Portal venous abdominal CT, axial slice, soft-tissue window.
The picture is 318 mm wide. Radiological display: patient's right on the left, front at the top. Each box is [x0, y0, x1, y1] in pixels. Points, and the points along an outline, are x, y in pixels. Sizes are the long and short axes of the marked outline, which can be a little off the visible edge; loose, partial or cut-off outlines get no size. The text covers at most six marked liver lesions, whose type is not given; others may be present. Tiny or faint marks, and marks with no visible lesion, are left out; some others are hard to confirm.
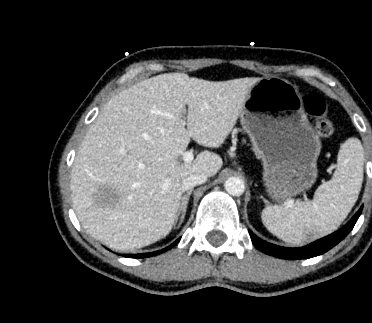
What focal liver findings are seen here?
This slice shows a hypoattenuating lesion in the right lobe, about 2.6 x 2.2 cm.
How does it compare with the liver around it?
It measures about 90 HU against about 140 HU in the liver around it.
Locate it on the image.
Outline: 99,184 108,184 114,187 118,191 120,195 120,201 117,206 114,208 103,208 93,203 91,195 96,186.